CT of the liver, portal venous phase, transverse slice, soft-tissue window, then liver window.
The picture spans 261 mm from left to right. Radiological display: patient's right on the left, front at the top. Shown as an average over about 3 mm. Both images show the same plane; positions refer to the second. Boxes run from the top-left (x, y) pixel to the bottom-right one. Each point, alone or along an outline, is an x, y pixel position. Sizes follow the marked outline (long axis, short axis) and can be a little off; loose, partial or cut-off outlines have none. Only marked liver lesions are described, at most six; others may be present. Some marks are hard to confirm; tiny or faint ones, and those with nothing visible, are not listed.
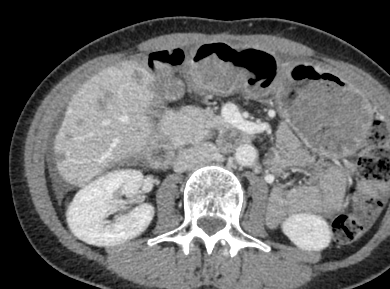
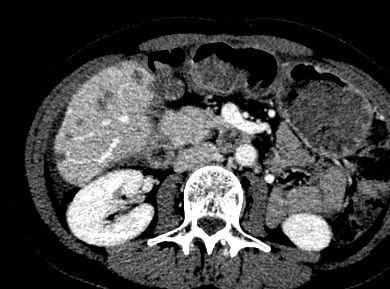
Findings: Three focal liver lesions are marked on this slice. (1) 11 by 6 mm ovoid hypoattenuating lesion in the right lobe, anteriorly, within (98, 94) to (109, 108). (2) 6 mm hypoattenuating focal lesion in the liver, within (134, 72) to (140, 80). (3) Hypoattenuating focal lesion, 5 mm, in the right hepatic lobe, within (58, 154) to (64, 159). Lesions 2 and 3 are too small to characterize.
Summary: Multiple liver lesions, up to 1.1 cm here. All are hypoattenuating to the liver.